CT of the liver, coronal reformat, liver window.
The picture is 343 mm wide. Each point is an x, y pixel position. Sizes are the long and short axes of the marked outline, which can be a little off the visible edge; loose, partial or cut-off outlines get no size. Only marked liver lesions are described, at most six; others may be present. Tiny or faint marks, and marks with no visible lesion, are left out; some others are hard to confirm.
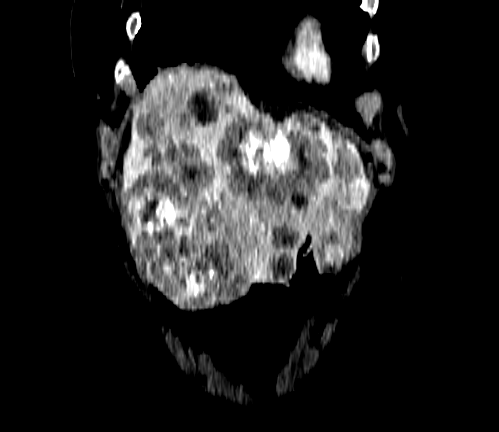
- Findings: There are eight marked areas on this plane; they are parts of two liver lesions. (1a) Large lobulated heterogeneous part in the liver, at (192, 266). (1b) Large heterogeneous part, in the left liver lobe, at (278, 165). (1c) 3.8 x 2.0 cm hypoattenuating part in the left lobe, subcapsular, at (284, 239). (1d) Hypoattenuating part in the left hepatic lobe, at (203, 108). (1e) 1.6 x 1.2 cm hypoattenuating part in the liver, at (152, 127). (1f) Hypoattenuating part, in the left liver lobe, at (221, 89).
- Appearance: Part 1a's attenuation is heterogeneous, from about 70 to 170 HU. It could be a cluster of lesions or two adjacent lesions that have merged.
- Impression: Multiple liver lesions.